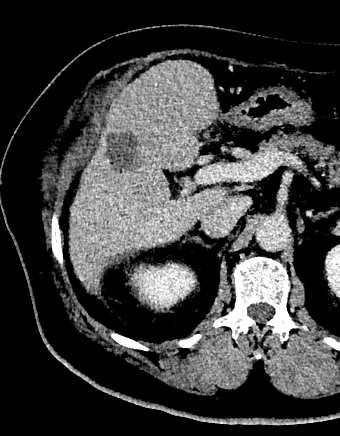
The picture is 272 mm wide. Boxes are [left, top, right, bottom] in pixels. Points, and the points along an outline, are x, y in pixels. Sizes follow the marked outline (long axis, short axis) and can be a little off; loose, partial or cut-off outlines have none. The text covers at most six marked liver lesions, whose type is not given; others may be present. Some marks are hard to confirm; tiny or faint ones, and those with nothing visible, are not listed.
CT of the liver, axial slice, narrow liver window (level 40, width 180 HU).
- Findings: There is a rounded hypoattenuating lesion in the right lobe. This slice passes near its lower end.
- Appearance: It is hypoattenuating to the liver parenchyma by about 40 HU (20 versus 60 HU).
- Position: (123, 149).
- Impression: Rounded hypoattenuating lesion in the right lobe on this slice.